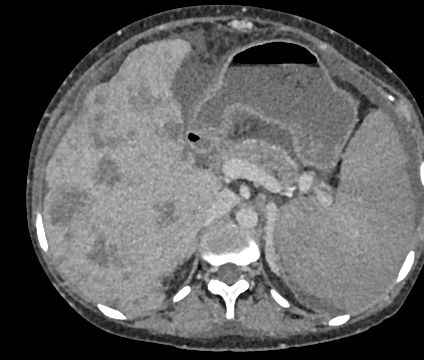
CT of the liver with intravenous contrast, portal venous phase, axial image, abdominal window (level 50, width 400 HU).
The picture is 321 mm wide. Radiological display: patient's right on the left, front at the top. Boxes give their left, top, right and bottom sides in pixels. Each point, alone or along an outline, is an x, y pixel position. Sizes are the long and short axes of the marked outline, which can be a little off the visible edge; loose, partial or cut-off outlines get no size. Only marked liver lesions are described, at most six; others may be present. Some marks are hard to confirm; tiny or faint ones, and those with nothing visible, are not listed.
- Findings: There are ten marked areas on this slice; they are parts of five liver lesions. (1a) Poorly enhancing, hypoattenuating part, in the right hepatic lobe, at (69, 202). This slice passes near its lower end. (1b) Lobulated hypoattenuating part in the right hepatic lobe, toward the back, at (103, 254). It is larger on the slices above. (1c) Hypoattenuating part in the right hepatic lobe, at (101, 135). This slice passes near its lower end. (1d) Hypoattenuating part in the liver, at (141, 100). It is larger on the slices above. (1e) Round hypoattenuating, poorly enhancing part, in the right lobe, at (107, 173). This slice passes near its lower end. (2) 21 by 15 mm ovoid hypoattenuating, poorly enhancing focal lesion mainly in the right lobe, within left=158, top=201, right=176, bottom=226.
- Appearance: Part 1a is hypoattenuating to the liver parenchyma by about 45 HU (50 versus 95 HU).
- Impression: Multiple liver lesions. All are hypoattenuating to the liver.